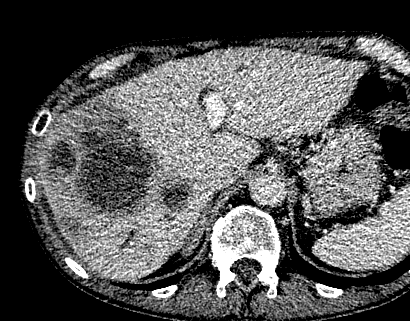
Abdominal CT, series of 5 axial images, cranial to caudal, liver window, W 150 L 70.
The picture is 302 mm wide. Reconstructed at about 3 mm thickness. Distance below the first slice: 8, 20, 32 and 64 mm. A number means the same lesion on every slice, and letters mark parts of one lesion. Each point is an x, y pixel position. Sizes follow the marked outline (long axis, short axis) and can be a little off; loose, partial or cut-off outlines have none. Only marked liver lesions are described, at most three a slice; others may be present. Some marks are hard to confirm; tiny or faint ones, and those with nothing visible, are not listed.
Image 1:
This slice shows three marked areas that join into one lesion outside it. (1a) 88 by 73 mm hypoattenuating part in the right liver lobe, at (113, 174). (1b) 24 by 22 mm round hypoattenuating part in the right lobe, at (174, 194). (1c) Hypoattenuating part in the right liver lobe, toward the back, at (73, 227). Part 1a measures about 40 HU against about 80 HU in the liver around it.
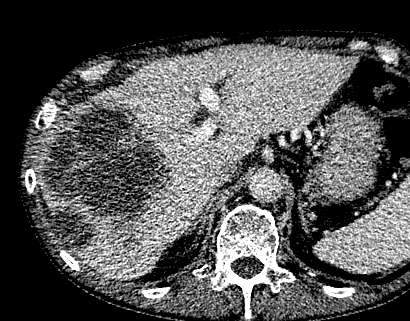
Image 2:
One marked liver lesion appears as two separate parts on this slice. (1a) Hypoattenuating part, 93 by 88 mm, in the right liver lobe, at (104, 161). (1b) 34 by 23 mm ovoid hypoattenuating part in the right hepatic lobe, toward the back, at (72, 228). Part 1a's attenuation is about 35 HU; the adjacent liver is about 85 HU.
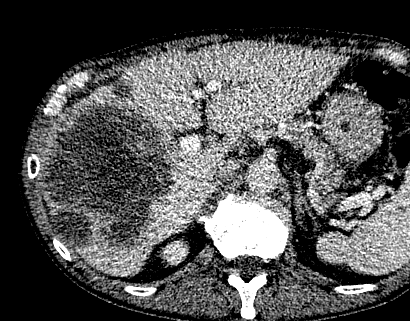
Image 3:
This slice shows three marked areas, which belong to two liver lesions. (1a) 108 by 95 mm hypoattenuating part in the right liver lobe, at (110, 162). (1b) Hypoattenuating part, 34 by 26 mm, in the right liver lobe, posteriorly, at (75, 228). (2) 15 by 13 mm rounded hypoattenuating focal lesion in the right hepatic lobe, toward the front, at (122, 90). Part 1a measures about 35 HU against about 85 HU in the liver around it.
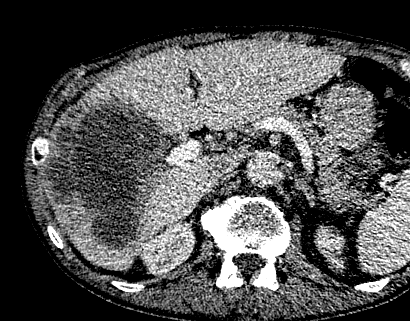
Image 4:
(1) A hypoattenuating lesion is seen in the right hepatic lobe; it measures about 110 by 98 mm on this slice. It measures about 35 HU against about 85 HU in the liver around it.
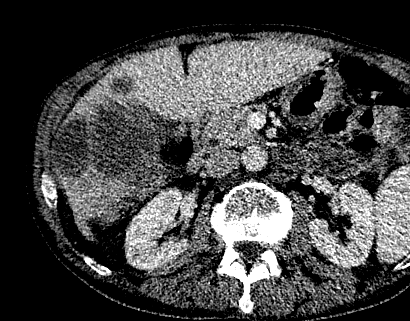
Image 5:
This slice shows two marked liver lesions. (1) Large hypoattenuating mass in the right hepatic lobe, at (122, 142). (3) 17 by 14 mm hypoattenuating lesion in the right lobe, anteriorly, at (123, 85). Lesion 1 measures about 35 HU against about 75 HU in the liver around it.
Summary: The scan holds three marked liver lesions in the right lobe.